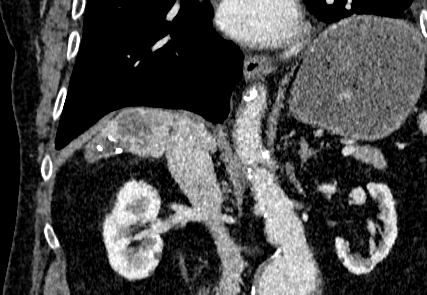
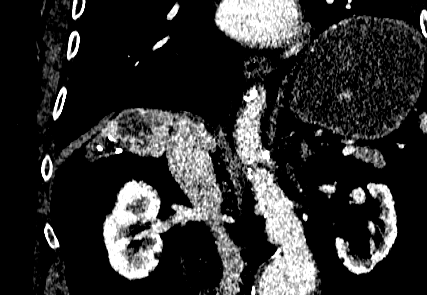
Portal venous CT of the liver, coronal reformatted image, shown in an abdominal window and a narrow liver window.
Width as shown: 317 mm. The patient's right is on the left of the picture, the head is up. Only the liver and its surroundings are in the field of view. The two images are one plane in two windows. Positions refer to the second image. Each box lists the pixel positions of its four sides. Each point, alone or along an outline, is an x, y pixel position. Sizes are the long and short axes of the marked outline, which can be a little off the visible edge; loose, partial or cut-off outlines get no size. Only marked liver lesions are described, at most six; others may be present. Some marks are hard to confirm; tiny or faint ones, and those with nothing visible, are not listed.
Rounded hypoattenuating mass in the liver, abutting the liver capsule, about 3.3 x 2.9 cm. It is hypoattenuating to the liver parenchyma by about 60 HU (60 versus 120 HU). It enhances only in part, measuring from about 25 to 105 HU. Its outline runs through (130, 110) (147, 110) (148, 112) (153, 113) (160, 121) (159, 126) (155, 127) (151, 134) (148, 136) (149, 143) (147, 146) (139, 146) (133, 140) (123, 138) (117, 132) (118, 120) (121, 116) (129, 112).